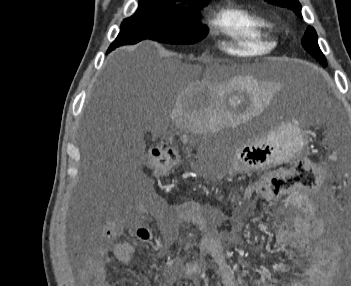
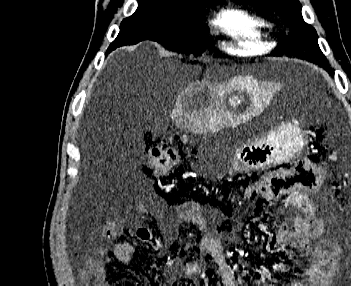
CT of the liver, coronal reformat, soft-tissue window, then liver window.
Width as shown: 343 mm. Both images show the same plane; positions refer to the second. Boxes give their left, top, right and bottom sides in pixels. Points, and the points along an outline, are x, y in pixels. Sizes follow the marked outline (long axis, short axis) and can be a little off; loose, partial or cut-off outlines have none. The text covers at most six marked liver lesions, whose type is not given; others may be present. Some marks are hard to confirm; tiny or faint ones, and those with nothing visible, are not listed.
This plane shows two marked liver lesions. (1) 34 by 29 mm round hypoattenuating lesion in the left lobe, within left=180, top=83, right=210, bottom=113. (2) Rounded hypoattenuating lesion, 28 by 26 mm, in the left hepatic lobe, within left=225, top=89, right=251, bottom=114. Lesion 1 is hypoattenuating to the liver parenchyma by about 20 HU (20 versus 40 HU).